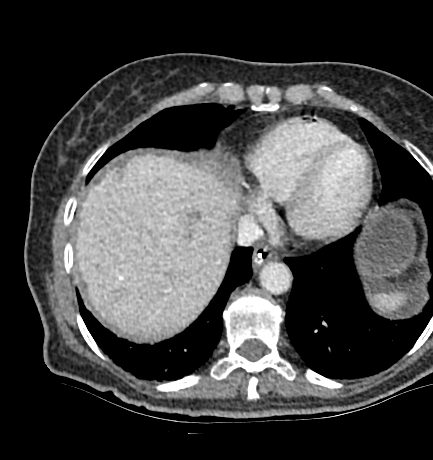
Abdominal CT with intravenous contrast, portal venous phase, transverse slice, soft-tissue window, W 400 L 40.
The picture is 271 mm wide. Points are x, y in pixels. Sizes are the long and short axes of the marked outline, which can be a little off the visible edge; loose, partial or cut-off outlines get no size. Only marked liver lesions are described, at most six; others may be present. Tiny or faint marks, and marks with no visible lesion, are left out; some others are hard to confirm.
This slice shows two marked liver lesions. (1) Hypoattenuating lesion in the liver, at (191, 220). It is larger on the slices below. (2) Hypoattenuating lesion in the right liver lobe, anteriorly, at (121, 164). Lesion 1's attenuation is about 90 HU; the adjacent liver is about 125 HU.